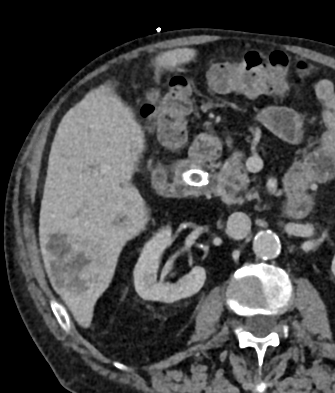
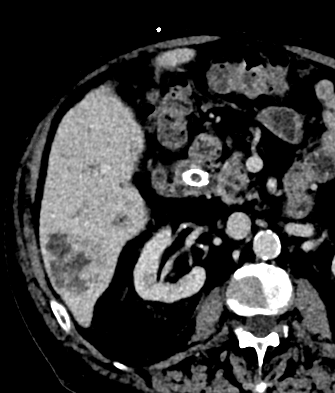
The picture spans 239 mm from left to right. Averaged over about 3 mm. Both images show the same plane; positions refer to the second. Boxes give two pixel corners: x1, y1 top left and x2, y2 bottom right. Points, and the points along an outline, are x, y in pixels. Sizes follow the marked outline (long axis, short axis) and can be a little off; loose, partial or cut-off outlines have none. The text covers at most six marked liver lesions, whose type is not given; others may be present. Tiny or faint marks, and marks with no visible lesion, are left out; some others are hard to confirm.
CT of the liver, portal venous phase, transverse slice, shown in an abdominal window and a narrow liver window.
Findings: A hypoattenuating mass lesion is seen in the right liver lobe. It measures about 60 HU against about 105 HU in the liver around it. It enhances only in part, measuring from about 25 to 100 HU. It lies at (73, 263).
Conclusion: Hypoattenuating mass lesion in the right liver lobe.